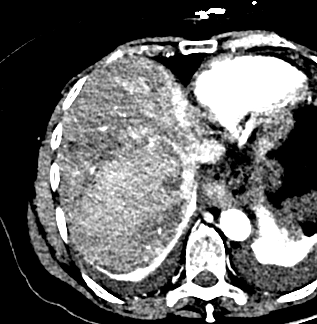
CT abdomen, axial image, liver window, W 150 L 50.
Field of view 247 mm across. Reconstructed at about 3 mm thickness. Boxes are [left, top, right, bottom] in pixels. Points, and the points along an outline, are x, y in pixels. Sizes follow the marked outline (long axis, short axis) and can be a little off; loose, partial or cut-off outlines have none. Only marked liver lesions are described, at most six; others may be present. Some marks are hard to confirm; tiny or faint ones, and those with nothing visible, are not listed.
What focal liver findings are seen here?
There is a large heterogeneous mass mostly in the right hepatic lobe.
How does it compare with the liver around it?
Its attenuation is heterogeneous, from about 40 to 100 HU.
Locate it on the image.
Position: (120, 196).